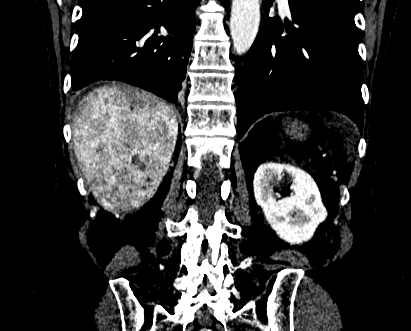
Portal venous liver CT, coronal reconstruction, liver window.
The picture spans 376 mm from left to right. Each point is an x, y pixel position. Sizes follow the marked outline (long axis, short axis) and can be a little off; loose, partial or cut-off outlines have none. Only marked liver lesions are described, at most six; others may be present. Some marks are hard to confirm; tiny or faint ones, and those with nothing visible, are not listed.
Findings: This plane shows at least three marked areas that join into one lesion outside it. (1a) Large slightly hypoattenuating part, in the right liver lobe, at (147, 168). (1b) Slightly hypoattenuating part, mostly in the right hepatic lobe, at (156, 131). (1c) Hypoattenuating part in the right hepatic lobe, at (101, 170). Part 1a is hypoattenuating to the liver parenchyma by about 15 HU (100 versus 115 HU). It enhances unevenly, from about 55 to 130 HU.